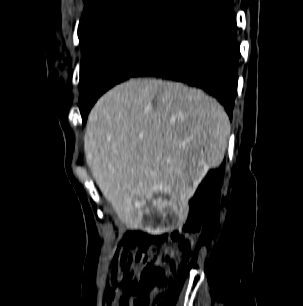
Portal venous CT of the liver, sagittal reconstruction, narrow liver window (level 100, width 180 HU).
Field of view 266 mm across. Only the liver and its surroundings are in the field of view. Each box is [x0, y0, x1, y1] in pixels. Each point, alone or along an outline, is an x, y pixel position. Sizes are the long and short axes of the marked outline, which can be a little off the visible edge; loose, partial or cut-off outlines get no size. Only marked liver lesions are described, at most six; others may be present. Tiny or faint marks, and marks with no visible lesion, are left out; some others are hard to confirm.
Description: This plane shows three marked areas, which belong to two liver lesions. (1a) Hypoattenuating part, in the right hepatic lobe, subcapsular, at (151, 217). (1b) Hypoattenuating part, in the right hepatic lobe, at (163, 197). (2) Hypoattenuating lesion in the right lobe, at (156, 98). Part 1a measures about 80 HU against about 110 HU in the liver around it. It enhances unevenly, from about 55 to 115 HU.
IMPRESSION: Multiple liver lesions in the right lobe. All are hypoattenuating to the liver.